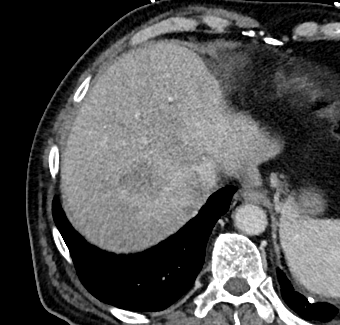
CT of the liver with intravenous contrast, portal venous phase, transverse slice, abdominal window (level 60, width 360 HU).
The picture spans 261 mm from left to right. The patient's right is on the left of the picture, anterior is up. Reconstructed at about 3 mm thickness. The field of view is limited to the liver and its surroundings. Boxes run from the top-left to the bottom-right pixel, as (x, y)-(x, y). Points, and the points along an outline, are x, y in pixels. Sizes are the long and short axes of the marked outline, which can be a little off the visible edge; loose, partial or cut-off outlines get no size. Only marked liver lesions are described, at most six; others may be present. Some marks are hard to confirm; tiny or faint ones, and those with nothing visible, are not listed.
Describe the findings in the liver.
Four focal liver lesions are marked on this slice. (1) Hypoattenuating lesion, 34 x 27 mm, in the right hepatic lobe, within (119, 161)-(163, 197). (2) Hypoattenuating lesion, 19 x 13 mm, in the liver, within (187, 179)-(205, 201). (3) Hypoattenuating lesion in the liver, at (175, 142). It is larger on the slices below. (4) Hypoattenuating lesion, 5 mm, in the liver, within (187, 208)-(192, 212). At this size, lesion 4 is too small to characterize.
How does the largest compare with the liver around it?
Lesion 1 measures about 70 HU against about 100 HU in the liver around it.